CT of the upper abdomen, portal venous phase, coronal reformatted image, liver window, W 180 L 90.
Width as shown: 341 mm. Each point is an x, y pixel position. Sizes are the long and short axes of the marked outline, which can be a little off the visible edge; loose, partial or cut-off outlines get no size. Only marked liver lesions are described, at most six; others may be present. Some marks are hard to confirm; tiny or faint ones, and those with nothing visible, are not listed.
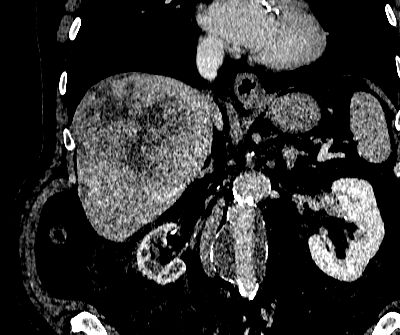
There is a large lobulated hypoattenuating lesion in the right hepatic lobe. Its attenuation is about 65 HU; the adjacent liver is about 95 HU. It enhances only in part, measuring from about 25 to 105 HU. It may consist of adjoining lesions. Location on the image: (130, 130).